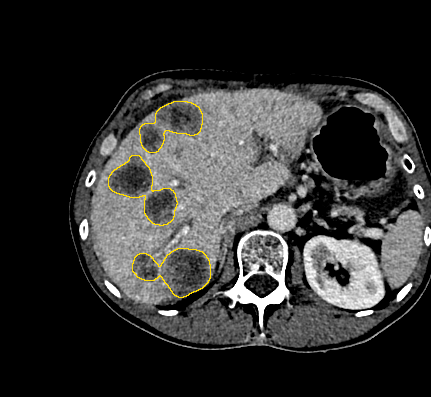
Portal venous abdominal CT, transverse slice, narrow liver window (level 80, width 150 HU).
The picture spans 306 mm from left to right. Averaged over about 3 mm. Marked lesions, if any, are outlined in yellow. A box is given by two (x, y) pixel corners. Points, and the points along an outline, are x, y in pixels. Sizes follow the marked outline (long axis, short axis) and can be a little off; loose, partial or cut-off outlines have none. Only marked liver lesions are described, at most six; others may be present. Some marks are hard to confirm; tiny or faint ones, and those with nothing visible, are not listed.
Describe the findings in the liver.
This slice shows three marked areas, which belong to two liver lesions. (1) Hypoattenuating, poorly enhancing lesion, 55 by 34 mm overall, in the right lobe, posteriorly, at (185, 271). (2a) Hypoattenuating, poorly enhancing part, 54 by 30 mm overall, in the right lobe, at (133, 179). (2b) Lobulated hypoattenuating, poorly enhancing part in the liver, 48 by 27 mm overall, at (181, 117).
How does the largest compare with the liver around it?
Lesion 1 measures about 50 HU against about 90 HU in the liver around it. Its outline is notched, as when neighboring lesions touch.